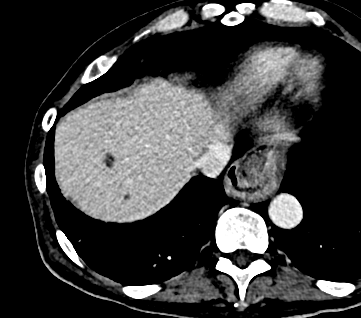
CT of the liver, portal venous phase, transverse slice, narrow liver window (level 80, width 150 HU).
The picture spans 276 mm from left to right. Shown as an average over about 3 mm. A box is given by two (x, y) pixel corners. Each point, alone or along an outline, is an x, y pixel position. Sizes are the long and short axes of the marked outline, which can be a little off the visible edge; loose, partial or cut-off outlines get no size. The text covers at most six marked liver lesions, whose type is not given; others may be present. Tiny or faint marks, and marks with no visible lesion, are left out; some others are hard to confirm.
- Findings: Two focal liver lesions are marked on this slice. (1) 9 x 7 mm hypoattenuating lesion in the right hepatic lobe, outline (107, 155) (111, 155) (113, 157) (113, 162) (110, 166) (105, 163) (105, 158). (2) 5 mm hypoattenuating focal lesion in the right lobe, within (124, 194)-(129, 199). At this size, lesion 2 is too small to characterize.
- Impression: Two liver lesions in the right lobe, the largest 9 mm on this slice.